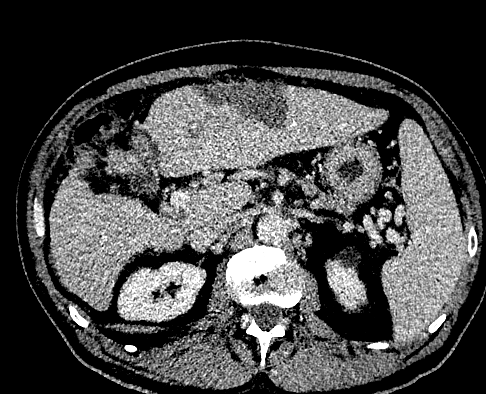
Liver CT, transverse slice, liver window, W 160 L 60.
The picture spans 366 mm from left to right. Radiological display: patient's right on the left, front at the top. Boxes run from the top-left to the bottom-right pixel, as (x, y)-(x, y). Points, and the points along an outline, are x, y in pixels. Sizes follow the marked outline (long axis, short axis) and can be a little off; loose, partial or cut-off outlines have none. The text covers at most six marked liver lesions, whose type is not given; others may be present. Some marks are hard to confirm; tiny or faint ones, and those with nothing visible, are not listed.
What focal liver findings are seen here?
There is a large hypoattenuating lesion in the left hepatic lobe, subcapsular. It is larger on the slices above.
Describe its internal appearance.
It is hypoattenuating to the liver parenchyma by about 40 HU (40 versus 80 HU).
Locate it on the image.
Position: (263, 101).